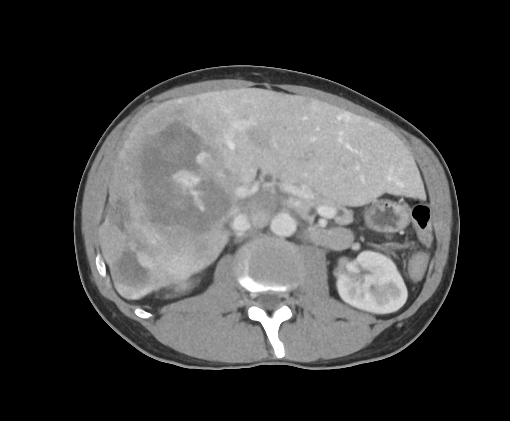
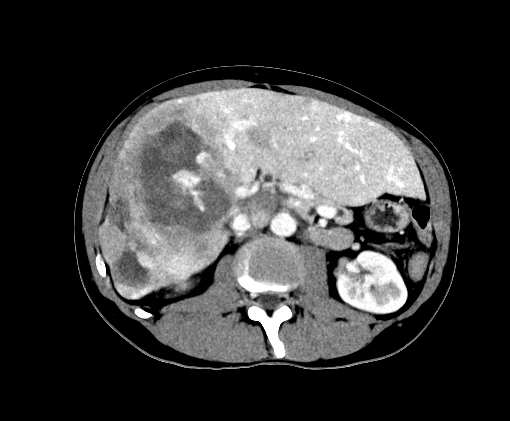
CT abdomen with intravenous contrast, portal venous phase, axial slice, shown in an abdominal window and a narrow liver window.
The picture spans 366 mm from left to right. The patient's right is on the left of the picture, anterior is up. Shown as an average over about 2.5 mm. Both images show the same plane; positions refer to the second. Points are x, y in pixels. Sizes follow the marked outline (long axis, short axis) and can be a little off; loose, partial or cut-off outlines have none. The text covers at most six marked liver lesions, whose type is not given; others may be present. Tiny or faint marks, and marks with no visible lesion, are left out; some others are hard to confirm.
{"findings": "This slice shows four marked areas, which belong to three liver lesions. (1a) Large hypoattenuating part, mainly in the right lobe, at (188, 206). This slice passes near its lower end. (2) 31 x 24 mm hypoattenuating, poorly enhancing mass lesion in the right liver lobe, at (129, 271). (3) Ovoid hypoattenuating lesion in the left liver lobe, at (259, 137). This slice passes near its lower end. (1b) Hypoattenuating, poorly enhancing part, in the right liver lobe, at (118, 207). This slice passes near its lower end.", "appearance": "Part 1a's attenuation is about 60 HU; the adjacent liver is about 100 HU. It enhances unevenly, from about 40 to 110 HU.", "impression": "Multiple liver lesions in both lobes. All are hypoattenuating to the liver."}